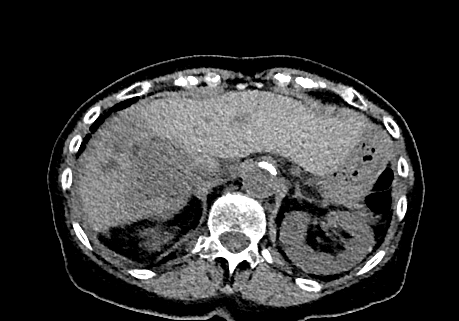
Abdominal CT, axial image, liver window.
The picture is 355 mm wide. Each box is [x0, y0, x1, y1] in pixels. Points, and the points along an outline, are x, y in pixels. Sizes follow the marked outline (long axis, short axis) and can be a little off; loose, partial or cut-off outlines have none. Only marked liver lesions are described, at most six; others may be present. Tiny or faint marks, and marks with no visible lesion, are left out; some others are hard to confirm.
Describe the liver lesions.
There is a large mass mainly in the right lobe.
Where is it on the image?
Position: (155, 167).